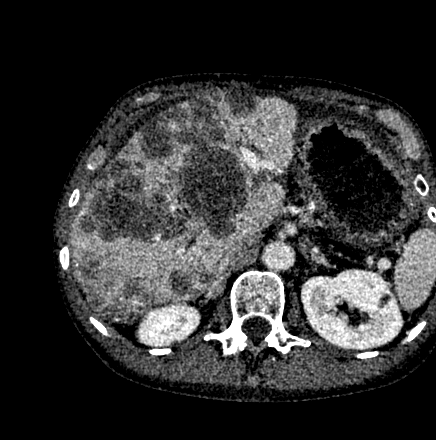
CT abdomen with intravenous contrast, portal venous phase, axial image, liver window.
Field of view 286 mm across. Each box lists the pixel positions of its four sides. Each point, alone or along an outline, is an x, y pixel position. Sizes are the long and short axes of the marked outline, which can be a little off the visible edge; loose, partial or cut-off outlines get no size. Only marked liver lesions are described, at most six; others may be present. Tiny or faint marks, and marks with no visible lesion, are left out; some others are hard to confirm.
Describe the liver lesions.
There are at least five marked areas on this slice; they are parts of at least two liver lesions. (1a) Lobulated hypoattenuating part, 122 by 91 mm overall, in the liver, within left=79, top=98, right=246, bottom=244. (1b) Hypoattenuating part mostly in the right hepatic lobe, at (193, 282). (1c) Poorly enhancing, hypoattenuating part, 24 by 22 mm, in the left hepatic lobe, within left=222, top=87, right=256, bottom=116. (1d) Hypoattenuating part in the right liver lobe, toward the back, at (132, 289). (2) Hypoattenuating lesion, in the right lobe, at (90, 268).
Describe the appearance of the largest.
Part 1a measures about 55 HU against about 110 HU in the liver around it. It is partially enhancing, ranging from about 25 to 95 HU. It may consist of adjoining lesions.